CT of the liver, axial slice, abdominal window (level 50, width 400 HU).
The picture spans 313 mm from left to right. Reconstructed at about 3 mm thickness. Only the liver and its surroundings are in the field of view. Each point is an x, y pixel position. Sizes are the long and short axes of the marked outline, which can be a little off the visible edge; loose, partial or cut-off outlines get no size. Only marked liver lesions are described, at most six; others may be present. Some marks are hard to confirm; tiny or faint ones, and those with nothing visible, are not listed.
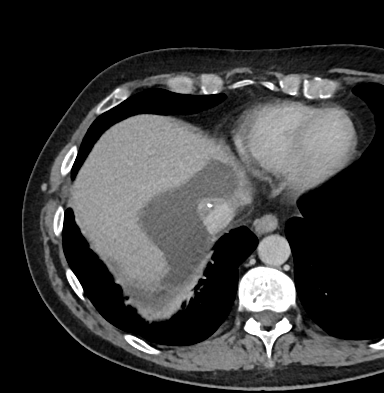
{"findings": "No focal liver lesion is marked on this slice. Liver attenuation is about 95 HU."}